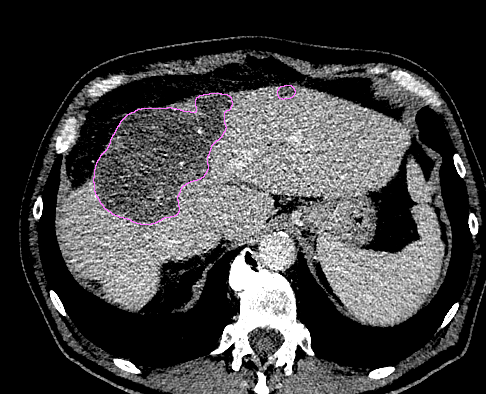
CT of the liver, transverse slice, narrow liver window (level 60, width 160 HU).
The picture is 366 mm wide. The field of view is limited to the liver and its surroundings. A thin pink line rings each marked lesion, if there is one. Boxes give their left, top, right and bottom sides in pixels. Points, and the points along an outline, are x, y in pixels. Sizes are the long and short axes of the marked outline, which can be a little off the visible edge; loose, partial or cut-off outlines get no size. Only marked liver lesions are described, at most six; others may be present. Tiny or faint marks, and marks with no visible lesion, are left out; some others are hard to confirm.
On this image: This slice shows two marked liver lesions. (1) Hypoattenuating lesion, 126 x 75 mm, in the liver, subcapsular, at (154, 152). (2) Ovoid hypoattenuating focal lesion, 13 x 9 mm, in the left hepatic lobe, subcapsular, at (284, 92). Lesion 1 is hypoattenuating to the liver parenchyma by about 40 HU (35 versus 75 HU).
Summary: Two liver lesions in both lobes, the largest 12.6 cm on this slice.